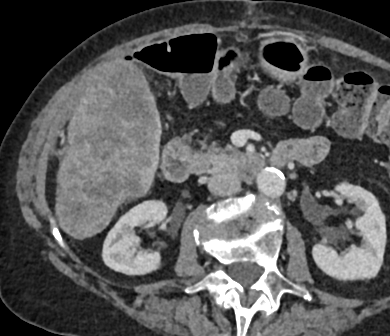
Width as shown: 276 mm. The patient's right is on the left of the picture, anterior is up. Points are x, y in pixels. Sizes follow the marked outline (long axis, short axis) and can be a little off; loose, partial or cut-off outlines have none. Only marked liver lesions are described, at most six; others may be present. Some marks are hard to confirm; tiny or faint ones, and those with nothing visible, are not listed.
CT abdomen with intravenous contrast, portal venous phase, transverse slice, soft-tissue window, W 400 L 50.
{"findings": "There is a mass mostly in the right hepatic lobe, measuring about 126 by 62 mm.", "appearance": "It enhances only in part, measuring from about 35 to 85 HU.", "impression": "Mass mostly in the right hepatic lobe, up to 12.6 cm here."}